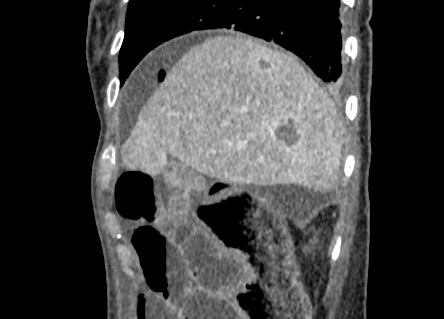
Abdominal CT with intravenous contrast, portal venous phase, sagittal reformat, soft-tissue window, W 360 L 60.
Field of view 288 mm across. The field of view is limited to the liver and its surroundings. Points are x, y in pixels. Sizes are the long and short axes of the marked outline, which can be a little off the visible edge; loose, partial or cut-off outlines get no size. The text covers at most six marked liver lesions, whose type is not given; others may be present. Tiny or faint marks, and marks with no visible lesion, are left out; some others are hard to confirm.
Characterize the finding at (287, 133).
Round hypoattenuating, poorly enhancing focal lesion in the right hepatic lobe, toward the back, about 17 x 15 mm. Its attenuation is about 60 HU; the adjacent liver is about 130 HU. Its margin is well defined.
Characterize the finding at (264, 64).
Hypoattenuating lesion in the right liver lobe, about 7 mm. It is too small to characterize.